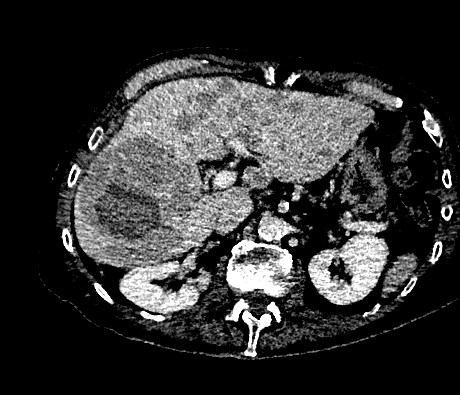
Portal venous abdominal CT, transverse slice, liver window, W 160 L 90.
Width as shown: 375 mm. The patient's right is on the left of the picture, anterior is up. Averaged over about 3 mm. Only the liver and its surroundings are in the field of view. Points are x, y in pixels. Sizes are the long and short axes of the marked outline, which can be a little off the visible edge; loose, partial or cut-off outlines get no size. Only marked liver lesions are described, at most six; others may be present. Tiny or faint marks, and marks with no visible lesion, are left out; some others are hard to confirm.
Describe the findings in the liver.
There are at least four marked areas on this slice; they are parts of at least three liver lesions. (1) 99 by 94 mm round hypoattenuating lesion mainly in the right lobe, at (140, 191). (2) Hypoattenuating mass, mainly in the left lobe, at (206, 99). (3a) Slightly hypoattenuating part, in the left lobe, at (256, 110). This slice passes near its lower end. (3b) Ovoid hypoattenuating part in the left hepatic lobe, at (295, 106). This slice passes near its lower end.
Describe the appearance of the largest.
Lesion 1 measures about 80 HU against about 110 HU in the liver around it. It shows heterogeneous contrast enhancement, from about 45 to 110 HU.